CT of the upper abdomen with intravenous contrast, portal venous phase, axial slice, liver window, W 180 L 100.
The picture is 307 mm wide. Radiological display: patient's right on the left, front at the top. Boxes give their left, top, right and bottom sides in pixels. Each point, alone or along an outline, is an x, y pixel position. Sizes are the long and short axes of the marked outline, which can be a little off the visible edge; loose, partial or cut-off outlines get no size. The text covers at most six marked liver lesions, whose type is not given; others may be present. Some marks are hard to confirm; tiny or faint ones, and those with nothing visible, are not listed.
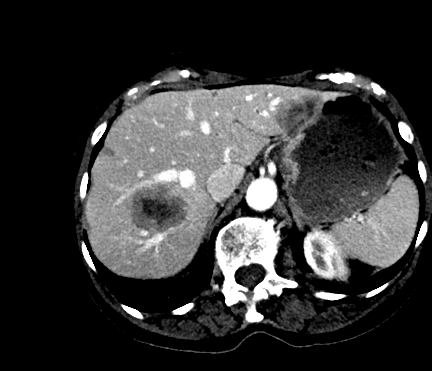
Two marked liver lesions are seen on this slice. (1) 41 x 35 mm rounded hypoattenuating lesion in the right liver lobe, outline (158, 184) (168, 186) (184, 201) (185, 217) (179, 223) (164, 230) (147, 230) (140, 228) (132, 220) (130, 209) (131, 198) (138, 190). (2) Oval hypoattenuating lesion, 32 x 24 mm, mainly in the left lobe, outline (308, 97) (313, 98) (316, 103) (313, 115) (296, 133) (288, 134) (280, 127) (276, 121) (275, 115) (277, 106) (280, 103) (285, 102) (299, 102). Lesion 1's attenuation is about 70 HU; the adjacent liver is about 120 HU. It is partially enhancing, ranging from about 30 to 95 HU.